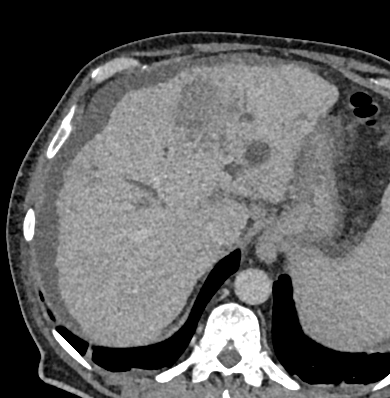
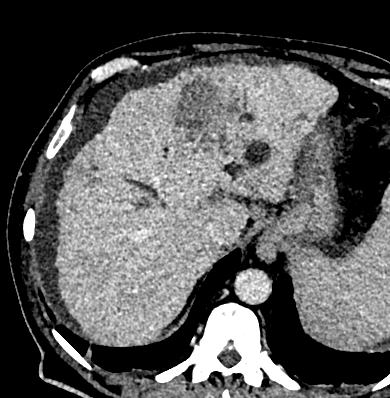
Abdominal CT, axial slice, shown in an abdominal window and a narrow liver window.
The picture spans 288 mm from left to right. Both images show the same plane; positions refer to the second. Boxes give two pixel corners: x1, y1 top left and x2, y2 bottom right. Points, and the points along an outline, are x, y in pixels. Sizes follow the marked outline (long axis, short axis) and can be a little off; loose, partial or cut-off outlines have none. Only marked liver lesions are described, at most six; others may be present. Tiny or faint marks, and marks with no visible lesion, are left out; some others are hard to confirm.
{"findings": "Three focal liver lesions are marked on this slice. (1) Large hypoattenuating mass lesion in the left lobe, at (205, 116). (2) Mildly hypoattenuating focal lesion, in the right lobe, at (88, 173). (3) Round hypoattenuating focal lesion, 21 by 18 mm, in the left hepatic lobe, outline 254,141 264,142 269,148 269,155 267,160 257,166 249,165 244,159 244,154 247,146.", "appearance": "Lesion 1 measures about 60 HU against about 85 HU in the liver around it.", "impression": "Three liver lesions in both lobes on this slice. All are hypoattenuating to the liver."}